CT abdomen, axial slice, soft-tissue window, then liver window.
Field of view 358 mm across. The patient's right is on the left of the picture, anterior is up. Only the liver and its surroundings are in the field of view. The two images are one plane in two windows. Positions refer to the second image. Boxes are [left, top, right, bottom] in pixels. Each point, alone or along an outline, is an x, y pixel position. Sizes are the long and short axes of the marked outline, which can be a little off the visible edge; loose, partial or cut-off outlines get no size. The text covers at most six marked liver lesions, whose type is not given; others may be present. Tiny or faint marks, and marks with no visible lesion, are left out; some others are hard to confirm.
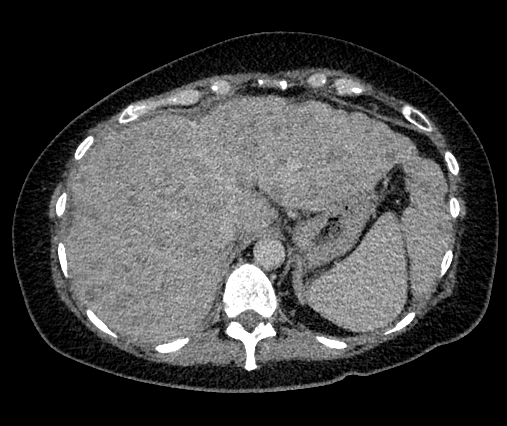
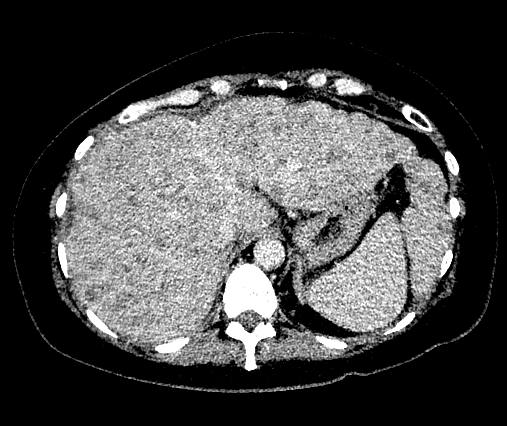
At least three marked liver lesions are seen on this slice. (1) Hypoattenuating lesion, 11 x 11 mm, in the right lobe, toward the back, within [86, 287, 100, 301]. (2) Hypoattenuating lesion, in the right lobe, posteriorly, at (122, 301). (3) Hypoattenuating lesion, 7 mm, in the left liver lobe, within [386, 152, 394, 160]. Lesion 3 is too small to characterize. Lesion 1 measures about 45 HU against about 75 HU in the liver around it.